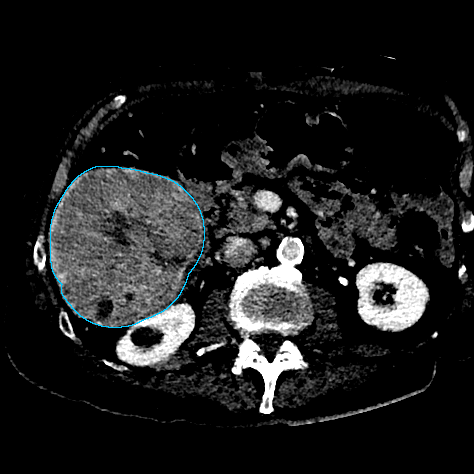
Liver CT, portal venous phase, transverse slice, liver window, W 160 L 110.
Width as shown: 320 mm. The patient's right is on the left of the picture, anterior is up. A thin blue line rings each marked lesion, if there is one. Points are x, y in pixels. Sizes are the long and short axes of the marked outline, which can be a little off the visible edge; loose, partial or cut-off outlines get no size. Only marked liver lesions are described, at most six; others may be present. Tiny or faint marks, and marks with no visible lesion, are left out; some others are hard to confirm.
- Findings: A mass lesion is seen mostly in the right hepatic lobe, subcapsular; it measures about 11.0 x 10.2 cm on this slice.
- Impression: Mass lesion, 11.0 cm, mostly in the right hepatic lobe.